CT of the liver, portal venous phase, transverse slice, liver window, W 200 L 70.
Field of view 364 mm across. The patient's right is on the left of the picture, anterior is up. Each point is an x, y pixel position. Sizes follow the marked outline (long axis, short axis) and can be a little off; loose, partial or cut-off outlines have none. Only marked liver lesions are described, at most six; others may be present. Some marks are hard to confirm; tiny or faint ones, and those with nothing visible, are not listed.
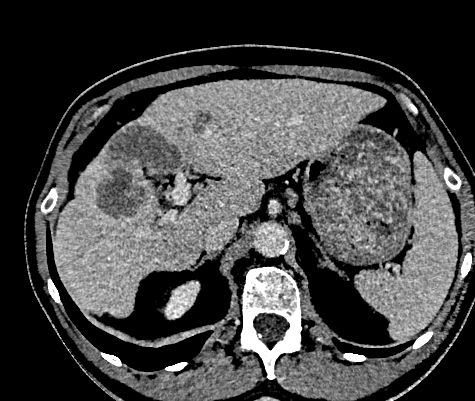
On this image: This slice shows two marked areas that join into one lesion outside it. (1a) Lobulated poorly enhancing, hypoattenuating part mainly in the right lobe, 76 x 50 mm overall, at (117, 194). (1b) 18 x 13 mm poorly enhancing, hypoattenuating part in the liver, at (202, 118). Part 1a's attenuation is about 45 HU; the adjacent liver is about 90 HU. It could be a cluster of lesions or two adjacent lesions that have merged.